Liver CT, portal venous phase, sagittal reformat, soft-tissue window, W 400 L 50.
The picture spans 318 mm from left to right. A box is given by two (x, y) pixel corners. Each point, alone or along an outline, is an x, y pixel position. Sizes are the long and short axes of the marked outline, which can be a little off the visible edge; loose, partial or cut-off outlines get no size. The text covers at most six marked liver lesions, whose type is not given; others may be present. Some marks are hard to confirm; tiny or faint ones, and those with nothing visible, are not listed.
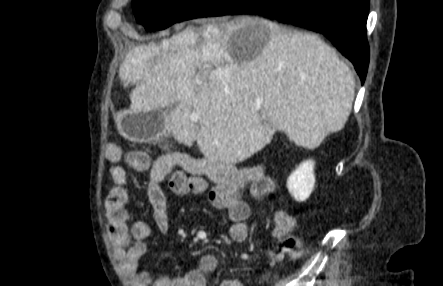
Findings: There is a hypoattenuating lesion in the right liver lobe, subcapsular. It is hypoattenuating to the liver parenchyma by about 70 HU (45 versus 115 HU). It is partially enhancing, ranging from about 25 to 90 HU. It lies at (246, 38).
Summary: Hypoattenuating lesion in the right liver lobe on this plane.